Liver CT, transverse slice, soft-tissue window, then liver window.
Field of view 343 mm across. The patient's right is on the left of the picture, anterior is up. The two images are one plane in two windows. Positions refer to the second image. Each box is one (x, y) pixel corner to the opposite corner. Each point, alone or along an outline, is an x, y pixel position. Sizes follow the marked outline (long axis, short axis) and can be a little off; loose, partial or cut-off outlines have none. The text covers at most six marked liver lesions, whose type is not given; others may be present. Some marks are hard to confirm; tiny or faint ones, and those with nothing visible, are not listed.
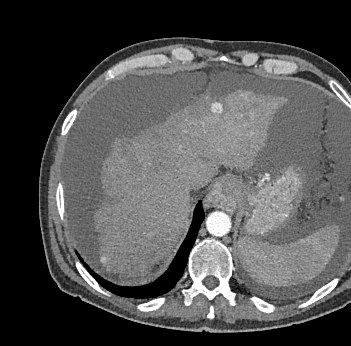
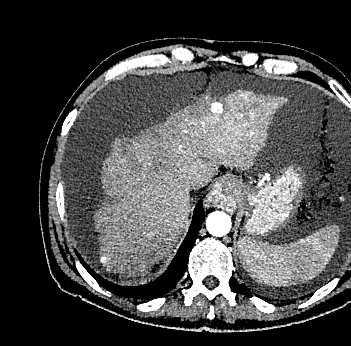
- Findings: This slice shows at least two marked liver lesions. (1) Hyperattenuating lesion in the left lobe, at (216, 107). This slice passes near its upper end. (2) 6 mm hyperattenuating lesion in the right hepatic lobe, within (101, 257) to (106, 262). At this size, lesion 2 is too small to characterize.
- Appearance: Lesion 1 is hyperattenuating to the liver parenchyma by about 90 HU (150 versus 60 HU).
- Impression: Multiple liver lesions in both lobes.